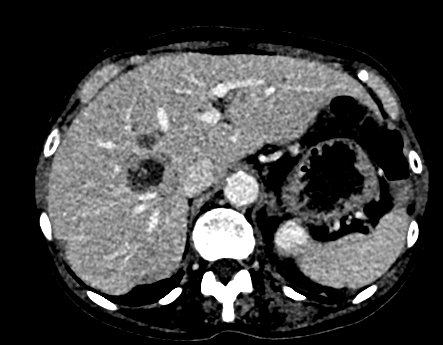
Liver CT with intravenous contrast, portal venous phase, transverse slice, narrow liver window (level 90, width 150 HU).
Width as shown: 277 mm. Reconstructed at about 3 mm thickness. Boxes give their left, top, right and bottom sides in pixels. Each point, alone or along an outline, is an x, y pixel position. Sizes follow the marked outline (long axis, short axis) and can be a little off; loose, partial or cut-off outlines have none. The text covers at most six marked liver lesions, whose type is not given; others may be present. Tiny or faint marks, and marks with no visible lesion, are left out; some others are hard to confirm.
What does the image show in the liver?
One marked liver lesion appears as two separate parts on this slice. (1a) 29 by 21 mm oval hypoattenuating part mainly in the right lobe, within left=126, top=155, right=167, bottom=192. (1b) Poorly enhancing, hypoattenuating part, 13 by 10 mm, in the liver, within left=137, top=134, right=156, bottom=149.
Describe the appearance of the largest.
Part 1a measures about 40 HU against about 100 HU in the liver around it. It enhances only in part, measuring from about 20 to 75 HU.